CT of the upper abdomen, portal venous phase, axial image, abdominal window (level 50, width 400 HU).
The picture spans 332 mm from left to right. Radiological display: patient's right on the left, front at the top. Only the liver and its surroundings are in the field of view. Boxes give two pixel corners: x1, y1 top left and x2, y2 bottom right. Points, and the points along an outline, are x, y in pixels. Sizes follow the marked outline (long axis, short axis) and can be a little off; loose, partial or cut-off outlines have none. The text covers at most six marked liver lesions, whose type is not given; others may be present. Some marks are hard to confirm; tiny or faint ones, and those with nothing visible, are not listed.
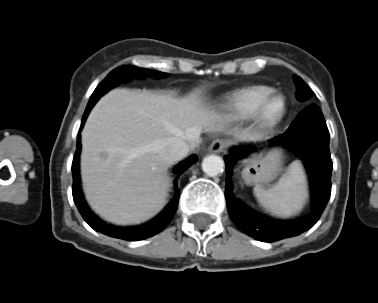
On this image: A hypoattenuating lesion is seen in the right lobe; it measures about 10 by 8 mm on this slice. It is hypoattenuating to the liver parenchyma by about 30 HU (75 versus 105 HU). Outline: 103,151 108,154 108,157 106,159 101,159 98,156 98,154.
Summary: Hypoattenuating lesion in the right lobe, up to 1.0 cm here.